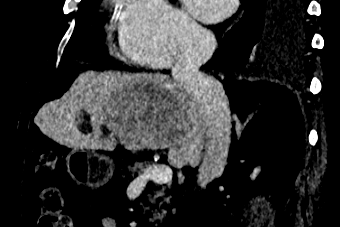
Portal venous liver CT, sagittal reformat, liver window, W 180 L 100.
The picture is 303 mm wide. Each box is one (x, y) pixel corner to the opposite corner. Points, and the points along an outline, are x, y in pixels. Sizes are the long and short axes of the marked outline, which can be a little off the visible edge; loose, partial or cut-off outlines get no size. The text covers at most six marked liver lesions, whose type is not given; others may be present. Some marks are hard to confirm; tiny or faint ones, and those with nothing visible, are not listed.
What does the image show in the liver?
Hypoattenuating mass in the liver, about 79 by 64 mm.
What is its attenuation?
It measures about 80 HU against about 100 HU in the liver around it.
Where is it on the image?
Its bounding box is (102, 78) to (189, 148).